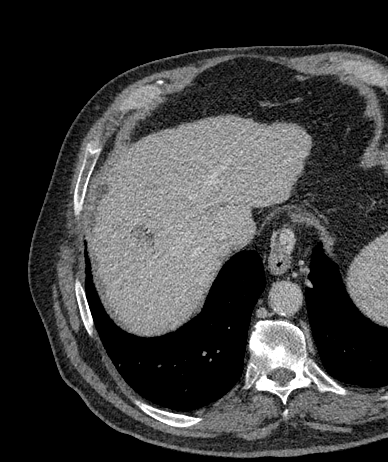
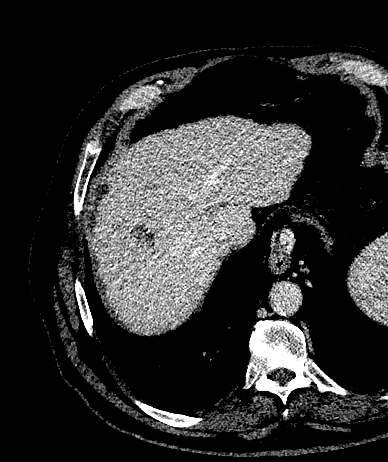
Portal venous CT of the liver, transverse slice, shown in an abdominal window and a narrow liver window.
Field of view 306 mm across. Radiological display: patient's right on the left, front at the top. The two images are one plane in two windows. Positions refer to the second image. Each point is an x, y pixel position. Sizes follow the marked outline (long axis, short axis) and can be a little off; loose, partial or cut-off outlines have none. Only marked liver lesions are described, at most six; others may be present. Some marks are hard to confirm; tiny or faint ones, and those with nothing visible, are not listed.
Findings: There is an ovoid poorly enhancing, hypoattenuating focal lesion in the right lobe, measuring about 20 x 15 mm. It measures about 60 HU against about 90 HU in the liver around it.
Impression: Ovoid poorly enhancing, hypoattenuating focal lesion in the right lobe, 2.0 cm on this slice.